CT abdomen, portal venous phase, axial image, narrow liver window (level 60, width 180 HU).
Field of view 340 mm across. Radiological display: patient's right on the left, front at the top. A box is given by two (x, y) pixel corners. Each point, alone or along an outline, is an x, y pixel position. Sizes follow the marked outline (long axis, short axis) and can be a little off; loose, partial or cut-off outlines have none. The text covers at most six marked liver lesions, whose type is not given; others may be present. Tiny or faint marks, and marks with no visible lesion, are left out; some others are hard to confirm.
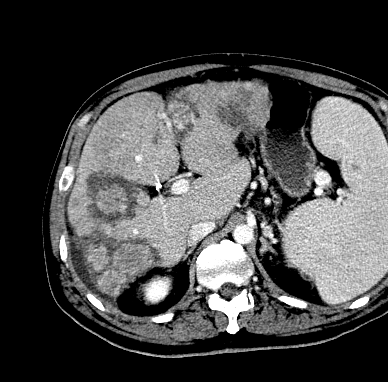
This slice shows at least four marked areas that join into one lesion outside it. (1a) Hypoattenuating part, 7.7 x 5.0 cm, in the right hepatic lobe, outline (95, 231) (101, 231) (118, 241) (135, 239) (145, 240) (156, 250) (160, 258) (160, 263) (133, 277) (124, 285) (115, 290) (109, 291) (100, 289) (86, 280) (86, 276) (73, 261) (73, 257) (78, 249) (81, 239). (1b) 5.4 x 4.6 cm round hypoattenuating, poorly enhancing part in the right liver lobe, outline (95, 172) (105, 173) (107, 172) (119, 175) (136, 186) (138, 191) (136, 197) (138, 206) (135, 212) (135, 215) (133, 217) (123, 218) (115, 224) (111, 225) (95, 220) (89, 216) (87, 210) (88, 187) (86, 180) (90, 174). (1c) Hypoattenuating, poorly enhancing part, in the left lobe, at (233, 113). (1d) 3.7 x 2.6 cm oval heterogeneously enhancing part mainly in the left lobe, outline (181, 92) (185, 92) (195, 103) (197, 113) (192, 120) (190, 128) (183, 134) (179, 131) (177, 126) (168, 116) (168, 110) (171, 101) (177, 94). Part 1a's attenuation is about 65 HU; the adjacent liver is about 85 HU. It enhances only in part, measuring from about 20 to 85 HU.